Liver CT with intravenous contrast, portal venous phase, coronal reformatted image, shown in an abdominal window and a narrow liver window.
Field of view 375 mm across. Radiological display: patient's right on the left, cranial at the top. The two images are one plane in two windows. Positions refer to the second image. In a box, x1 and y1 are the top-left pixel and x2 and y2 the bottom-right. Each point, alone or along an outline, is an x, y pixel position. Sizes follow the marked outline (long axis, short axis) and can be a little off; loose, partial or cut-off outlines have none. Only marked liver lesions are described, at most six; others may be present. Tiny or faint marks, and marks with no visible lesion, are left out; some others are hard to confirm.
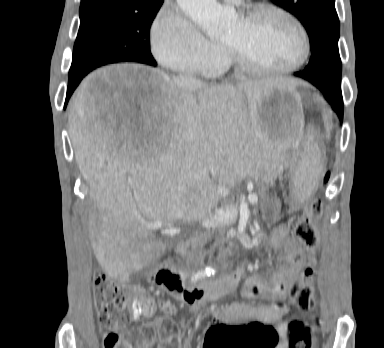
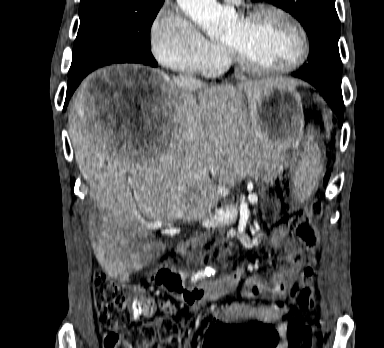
{"findings": "There are at least three marked areas on this plane; they are parts of at least two liver lesions. (1) 10.8 x 8.9 cm hypoattenuating lesion mainly in the right lobe, subcapsular, outline 121,63 156,70 167,80 174,96 173,103 179,128 172,135 169,149 160,155 157,163 153,165 132,163 119,155 92,132 89,117 82,116 82,104 88,101 89,86 100,81 100,68 120,66. (2a) Poorly enhancing, hypoattenuating part, 5.4 x 4.4 cm, in the left liver lobe, outline 268,88 279,88 280,90 288,90 289,92 292,92 294,94 300,113 300,128 296,136 293,136 292,138 286,138 285,140 271,140 261,130 257,122 257,106 258,102 262,97 262,94. (2b) Hypoattenuating part in the left lobe, at (289, 156).", "appearance": "Lesion 1's attenuation is about 65 HU; the adjacent liver is about 100 HU.", "impression": "Multiple liver lesions in both lobes, up to 10.8 cm here. All are hypoattenuating to the liver."}